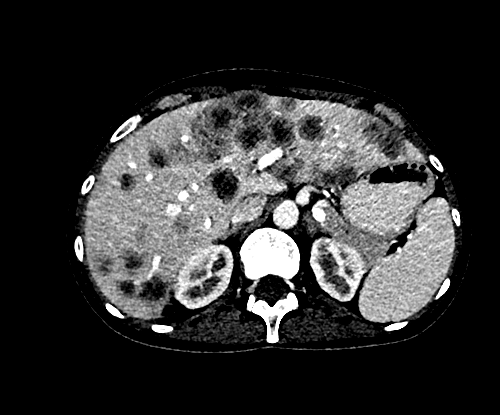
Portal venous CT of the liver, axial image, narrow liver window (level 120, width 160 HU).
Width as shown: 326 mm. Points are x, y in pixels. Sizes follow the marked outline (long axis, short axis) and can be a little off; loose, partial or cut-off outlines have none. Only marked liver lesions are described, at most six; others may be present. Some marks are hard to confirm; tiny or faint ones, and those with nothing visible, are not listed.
This slice shows 11 marked areas, which belong to six liver lesions. (1a) Hypoattenuating part in the liver, 11.6 x 5.3 cm overall, at (250, 120). (2) 3.8 x 1.8 cm hypoattenuating mass lesion in the left liver lobe, at (388, 140). (1b) 2.3 x 1.7 cm ovoid hypoattenuating part in the liver, at (224, 182). (1c) Lobulated hypoattenuating part, 2.9 x 1.4 cm overall, in the liver, at (345, 173). (3a) 1.9 x 1.7 cm round hypoattenuating, poorly enhancing part in the right liver lobe, toward the back, at (154, 288). (3b) Rounded hypoattenuating part, 1.5 x 1.3 cm, in the right hepatic lobe, posteriorly, at (133, 260). Part 1a's attenuation is about 90 HU; the adjacent liver is about 145 HU. It shows heterogeneous contrast enhancement, from about 45 to 135 HU. Its outline is notched, as when neighboring lesions touch.